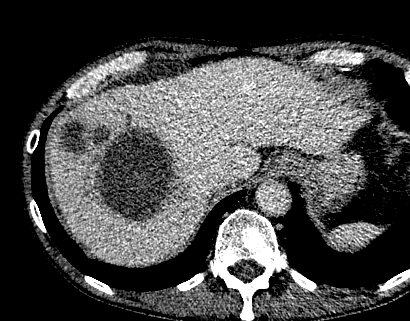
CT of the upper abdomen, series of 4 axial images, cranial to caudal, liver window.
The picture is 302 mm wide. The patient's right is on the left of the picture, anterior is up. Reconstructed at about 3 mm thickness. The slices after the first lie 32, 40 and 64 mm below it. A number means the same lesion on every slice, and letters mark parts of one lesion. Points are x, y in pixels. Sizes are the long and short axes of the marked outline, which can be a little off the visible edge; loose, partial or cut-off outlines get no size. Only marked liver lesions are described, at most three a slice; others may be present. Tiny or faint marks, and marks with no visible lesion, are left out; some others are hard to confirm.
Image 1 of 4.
(1) Large hypoattenuating mass lesion mostly in the right hepatic lobe. It is hypoattenuating to the liver parenchyma by about 55 HU (30 versus 85 HU). It may consist of adjoining lesions. Location on the image: (136, 178).
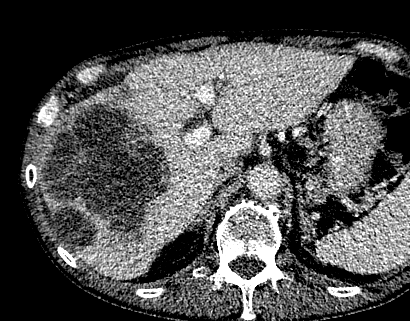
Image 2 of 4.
There are three marked areas on this slice; they are parts of two liver lesions. (1a) Hypoattenuating part, 103 x 90 mm, in the right liver lobe, at (106, 160). (1b) 37 x 26 mm hypoattenuating part in the right hepatic lobe, toward the back, at (70, 226). (2) Hypoattenuating lesion, in the right liver lobe, anteriorly, at (124, 91). Part 1a measures about 30 HU against about 80 HU in the liver around it.
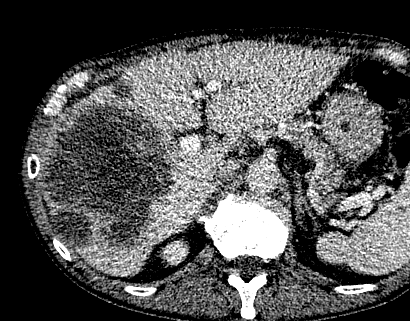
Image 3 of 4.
There are three marked areas on this slice; they are parts of two liver lesions. (1a) Hypoattenuating part, 108 x 95 mm, in the right liver lobe, at (110, 162). (1b) Hypoattenuating part, 34 x 26 mm, in the right hepatic lobe, posteriorly, at (75, 228). (2) Round hypoattenuating focal lesion, 15 x 13 mm, in the right hepatic lobe, toward the front, at (122, 90). Part 1a's attenuation is about 35 HU; the adjacent liver is about 85 HU.
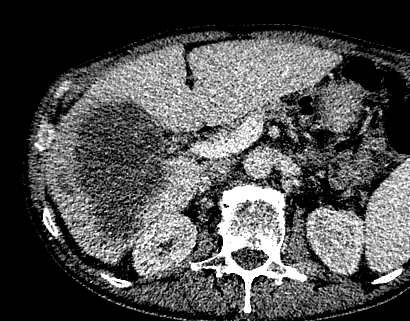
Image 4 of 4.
(1) This slice shows a hypoattenuating lesion in the right lobe, about 105 x 73 mm. It measures about 35 HU against about 80 HU in the liver around it.
Conclusion: Marked liver lesions in the right lobe; areas that are separate on one slice join above or below it.